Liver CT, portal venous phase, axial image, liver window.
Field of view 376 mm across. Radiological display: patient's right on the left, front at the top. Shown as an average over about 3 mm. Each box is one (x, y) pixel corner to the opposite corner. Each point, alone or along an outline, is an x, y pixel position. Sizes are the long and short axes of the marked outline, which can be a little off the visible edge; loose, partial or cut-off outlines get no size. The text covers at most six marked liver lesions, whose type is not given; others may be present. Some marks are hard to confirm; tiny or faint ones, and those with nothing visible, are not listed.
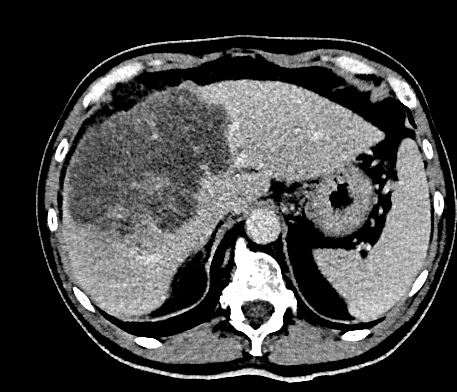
FINDINGS: This slice shows a poorly enhancing, hypoattenuating lesion mainly in the right lobe, about 155 x 107 mm. It is hypoattenuating to the liver parenchyma by about 45 HU (35 versus 80 HU). Position: (67, 88) to (230, 236).
Summary: Poorly enhancing, hypoattenuating lesion mainly in the right lobe, 15.5 cm on this slice.